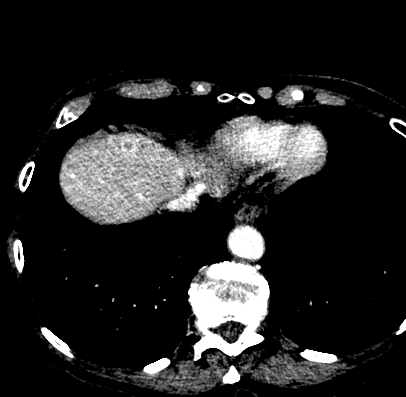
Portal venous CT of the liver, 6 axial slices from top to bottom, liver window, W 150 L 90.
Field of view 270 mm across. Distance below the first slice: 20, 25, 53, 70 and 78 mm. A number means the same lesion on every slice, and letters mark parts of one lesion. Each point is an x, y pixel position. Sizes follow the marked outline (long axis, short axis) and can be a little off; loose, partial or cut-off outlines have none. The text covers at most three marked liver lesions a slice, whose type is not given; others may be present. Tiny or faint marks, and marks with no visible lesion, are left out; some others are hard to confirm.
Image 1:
(1) There is a hypoattenuating lesion in the liver. Location on the image: (128, 146).
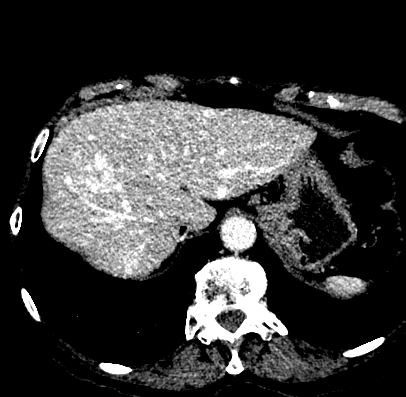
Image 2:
(2) This slice shows a hyperattenuating focal lesion in the right liver lobe. It measures about 150 HU against about 120 HU in the liver around it. Position: (101, 177).
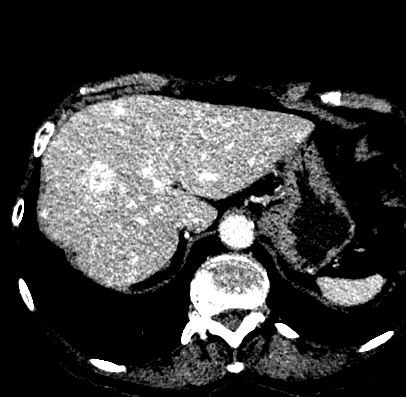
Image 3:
This slice shows two marked liver lesions. (2) Round hyperattenuating lesion, 1.7 x 1.4 cm, in the right liver lobe, at (101, 177). (3) Hyperattenuating lesion, 0.7 cm, in the liver, at (118, 108). Lesion 3 is too small to characterize. Lesion 2's attenuation is about 155 HU; the adjacent liver is about 120 HU.
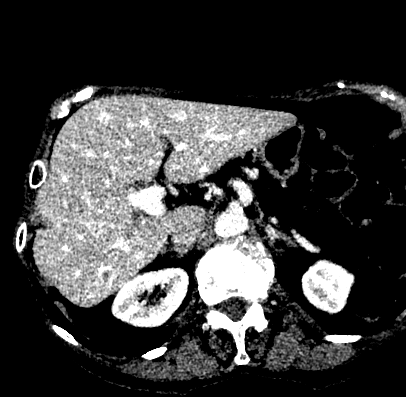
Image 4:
(4) There is a hypoattenuating focal lesion in the right hepatic lobe, posteriorly. Position: (105, 273).
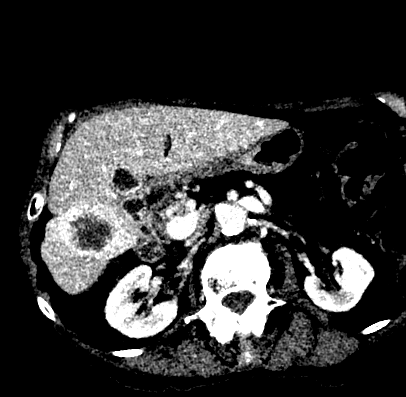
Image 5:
(5) This slice shows a poorly enhancing, hypoattenuating lesion in the right lobe, about 2.9 x 2.2 cm. It is hypoattenuating to the liver parenchyma by about 90 HU (55 versus 145 HU).
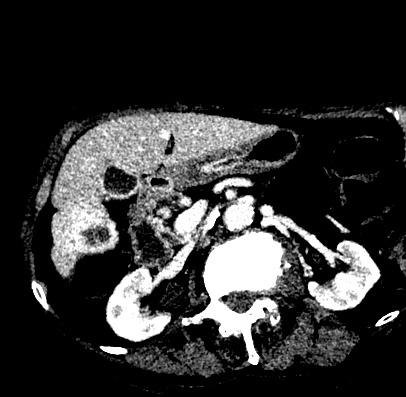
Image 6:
(5) An ovoid hypoattenuating, poorly enhancing lesion is seen in the right hepatic lobe; it measures about 1.9 x 1.4 cm on this slice. Its attenuation is about 55 HU; the adjacent liver is about 130 HU.
Impression: The scan holds five marked liver lesions. The largest spans 29 mm transverse, 24 mm anteroposterior and 22 mm craniocaudal, volume about 7.1 mL.